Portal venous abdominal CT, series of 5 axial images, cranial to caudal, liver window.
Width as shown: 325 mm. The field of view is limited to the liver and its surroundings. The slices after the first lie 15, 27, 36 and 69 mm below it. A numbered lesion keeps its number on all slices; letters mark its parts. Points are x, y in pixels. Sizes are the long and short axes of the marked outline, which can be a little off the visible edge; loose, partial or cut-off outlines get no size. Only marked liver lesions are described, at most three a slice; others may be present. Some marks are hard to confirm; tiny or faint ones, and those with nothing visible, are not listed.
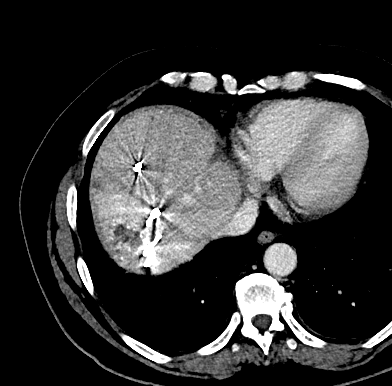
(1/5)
Two marked liver lesions are seen on this slice. (1) Large heterogeneous mass lesion in the right lobe, at (142, 242). (2) Hypoattenuating focal lesion in the liver, at (152, 118). Lesion 1 contains markedly hyperattenuating material (over 1000 HU).
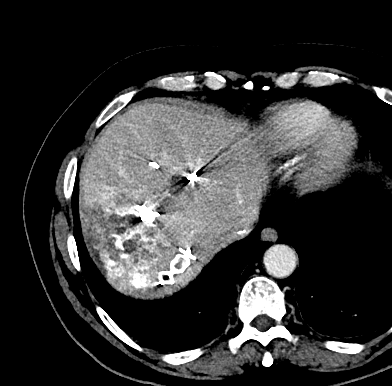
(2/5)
This slice shows two marked liver lesions. (1) Large heterogeneous mass, in the right liver lobe, subcapsular, at (124, 244). (3) Hypoattenuating lesion in the liver, at (177, 187). A markedly hyperattenuating focus of over 1000 HU lies within lesion 1.
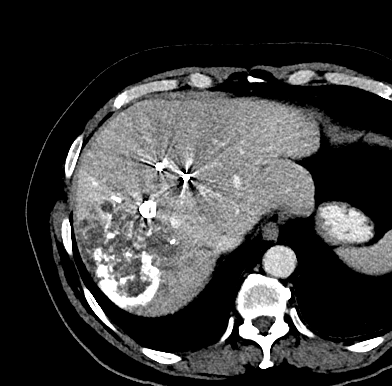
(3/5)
(1) Large heterogeneous mass in the right hepatic lobe. A markedly hyperattenuating focus of over 300 HU lies within it. It lies at (138, 269).
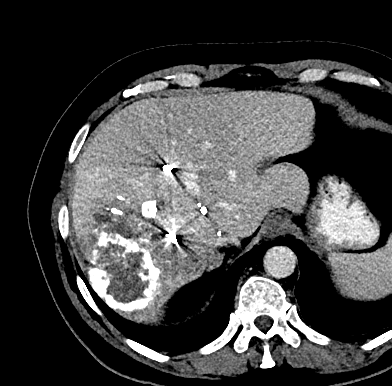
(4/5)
(1) Large heterogeneous mass lesion in the right lobe, subcapsular. Location on the image: (126, 277).
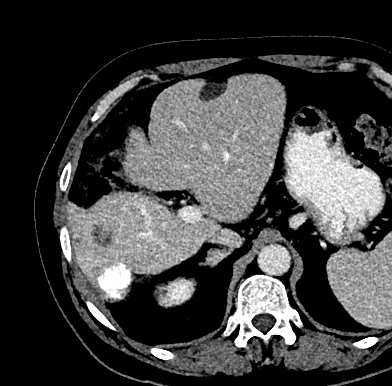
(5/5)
This slice shows three marked liver lesions. (1) Round hyperattenuating focal lesion in the right liver lobe, toward the back, at (117, 280). This slice passes near its lower end. (4) Oval hypoattenuating lesion, 2.2 x 1.5 cm, in the left lobe, abutting the liver capsule, at (211, 90). (5) Ovoid poorly enhancing, hypoattenuating lesion, 2.0 x 1.4 cm, in the right liver lobe, at (101, 237). Lesion 1 is heterogeneous.
Summary: Five marked liver lesions are seen on these slices in both lobes.